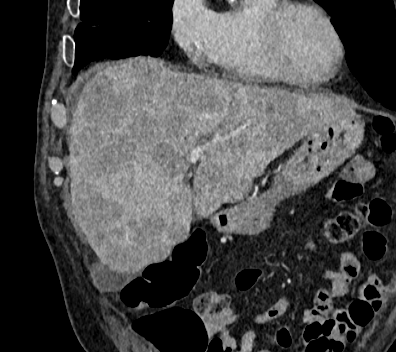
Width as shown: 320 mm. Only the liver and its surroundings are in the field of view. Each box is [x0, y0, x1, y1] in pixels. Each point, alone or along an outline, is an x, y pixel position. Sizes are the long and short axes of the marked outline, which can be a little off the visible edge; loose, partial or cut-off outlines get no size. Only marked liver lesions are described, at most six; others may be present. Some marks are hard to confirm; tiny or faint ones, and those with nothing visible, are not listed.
CT of the upper abdomen, portal venous phase, coronal reconstruction, soft-tissue window.
On this image: This plane shows at least five marked areas that join into one lesion outside it. (1a) Large hypoattenuating part in the liver, at (107, 142). (1b) Large lobulated hypoattenuating part, mainly in the right lobe, subcapsular, at (127, 244). (1c) Large hypoattenuating part, in the left lobe, at (288, 119). (1d) Lobulated hypoattenuating part, mostly in the left hepatic lobe, at (208, 102). (1e) Hypoattenuating part, 19 by 14 mm, in the left liver lobe, outline 239,134 244,135 248,143 247,147 243,150 237,151 229,150 225,145 226,141 230,137. Part 1a measures about 70 HU against about 90 HU in the liver around it. Its outline is notched, as when neighboring lesions touch.